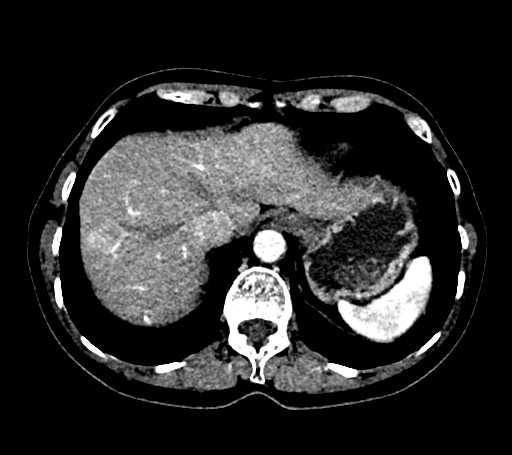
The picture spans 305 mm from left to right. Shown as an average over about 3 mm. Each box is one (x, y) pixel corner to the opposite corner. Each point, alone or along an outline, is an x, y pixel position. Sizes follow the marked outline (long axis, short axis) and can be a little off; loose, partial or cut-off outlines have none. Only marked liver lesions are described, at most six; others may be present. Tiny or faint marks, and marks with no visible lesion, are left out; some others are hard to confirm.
CT abdomen with intravenous contrast, portal venous phase, axial slice, narrow liver window (level 80, width 180 HU).
Hyperattenuating focal lesion in the right lobe. It is hyperattenuating to the liver parenchyma by about 20 HU (110 versus 90 HU). Position: (106, 239).